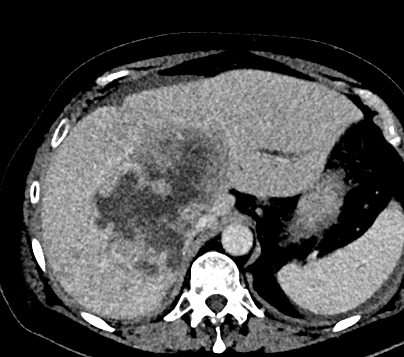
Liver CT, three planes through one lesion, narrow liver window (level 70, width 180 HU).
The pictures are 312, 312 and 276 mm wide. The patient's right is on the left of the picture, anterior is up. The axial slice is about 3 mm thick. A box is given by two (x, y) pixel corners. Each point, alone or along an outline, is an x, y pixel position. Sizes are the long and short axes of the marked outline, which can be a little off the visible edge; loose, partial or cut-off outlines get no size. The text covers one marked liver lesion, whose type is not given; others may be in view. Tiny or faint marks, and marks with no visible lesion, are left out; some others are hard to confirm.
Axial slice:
Hypoattenuating mass in the liver, about 125 by 80 mm. Its attenuation is about 45 HU; the adjacent liver is about 90 HU. It is heterogeneous, ranging from about 20 to 80 HU. It lies within (93, 125)-(229, 276).
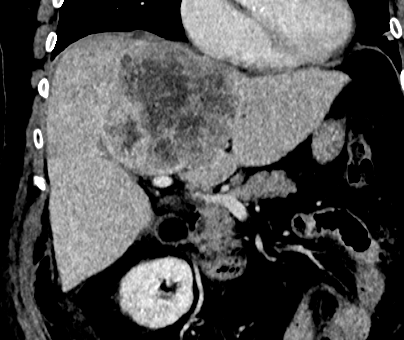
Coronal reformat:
It lies at (186, 105).
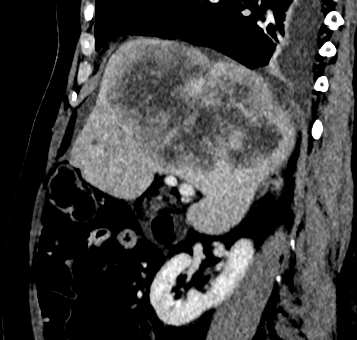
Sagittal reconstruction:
139 by 86 mm. Position: (108, 44)-(280, 171).
Summary: Hypoattenuating mass in the liver.